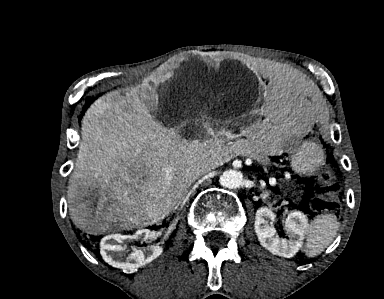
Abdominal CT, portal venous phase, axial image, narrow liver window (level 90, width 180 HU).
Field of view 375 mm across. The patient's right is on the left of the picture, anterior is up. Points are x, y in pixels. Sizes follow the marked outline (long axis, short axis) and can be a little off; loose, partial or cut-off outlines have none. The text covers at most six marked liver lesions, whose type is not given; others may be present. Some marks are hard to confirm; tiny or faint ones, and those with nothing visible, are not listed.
FINDINGS: At least four marked liver lesions are seen on this slice. (1) 11.2 x 8.5 cm hypoattenuating, poorly enhancing lesion mainly in the left lobe, at (198, 95). (2) Mass lesion with heterogeneous contrast enhancement in the right liver lobe, at (85, 201). (3) Slightly hypoattenuating lesion, in the right lobe, at (140, 172). This slice passes near its lower end. (4) Hypoattenuating lesion, in the left hepatic lobe, at (292, 143). It is larger on the slices above. Lesion 1 measures about 35 HU against about 95 HU in the liver around it.
Summary: Multiple liver lesions in both lobes, up to 11.2 cm here.